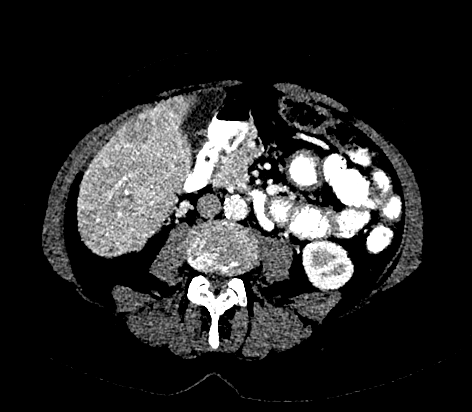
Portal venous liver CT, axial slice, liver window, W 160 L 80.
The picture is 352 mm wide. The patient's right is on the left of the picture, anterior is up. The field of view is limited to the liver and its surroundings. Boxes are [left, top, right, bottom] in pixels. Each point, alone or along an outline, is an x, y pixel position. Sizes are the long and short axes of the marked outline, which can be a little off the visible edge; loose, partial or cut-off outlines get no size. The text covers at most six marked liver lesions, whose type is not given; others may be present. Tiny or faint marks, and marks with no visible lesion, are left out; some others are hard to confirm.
{"findings": "A mildly hypoattenuating lesion is seen in the liver; it measures about 22 x 18 mm on this slice.", "appearance": "It is hypoattenuating to the liver parenchyma by about 15 HU (90 versus 105 HU).", "position": "It lies within [125, 119, 151, 141].", "impression": "Mildly hypoattenuating lesion in the liver, up to 2.2 cm here."}